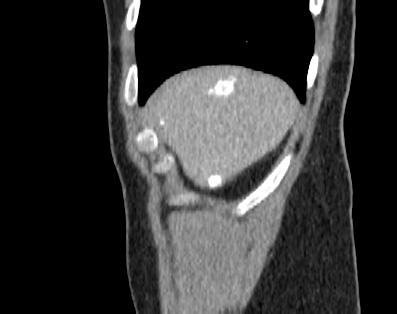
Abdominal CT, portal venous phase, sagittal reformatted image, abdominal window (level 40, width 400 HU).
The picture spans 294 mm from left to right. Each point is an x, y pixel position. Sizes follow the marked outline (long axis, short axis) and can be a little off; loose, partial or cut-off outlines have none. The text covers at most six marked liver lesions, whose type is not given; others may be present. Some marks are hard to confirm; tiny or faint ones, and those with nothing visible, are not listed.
Two focal liver lesions are marked on this plane. (1) Markedly hyperattenuating focal lesion in the right lobe, at (224, 87). (2) Markedly hyperattenuating lesion in the right liver lobe, at (214, 180). A markedly hyperattenuating focus of over 300 HU lies within lesion 1.